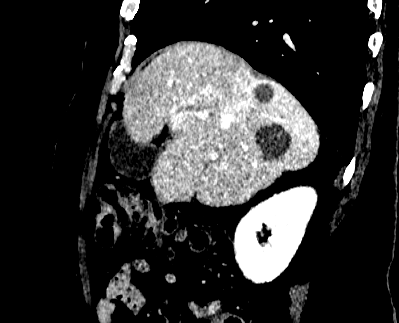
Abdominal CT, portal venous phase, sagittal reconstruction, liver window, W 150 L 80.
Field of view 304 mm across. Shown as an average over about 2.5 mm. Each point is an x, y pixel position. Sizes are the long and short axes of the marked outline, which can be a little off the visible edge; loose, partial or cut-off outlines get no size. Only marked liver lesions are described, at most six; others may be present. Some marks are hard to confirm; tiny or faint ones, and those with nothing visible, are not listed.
- Findings: Two marked liver lesions are seen on this plane. (1) Rounded hypoattenuating lesion, 29 x 27 mm, in the right liver lobe, posteriorly, at (273, 141). (2) Rounded hypoattenuating, poorly enhancing lesion, 16 x 15 mm, in the right hepatic lobe, toward the back, at (263, 93).
- Appearance: Lesion 1 is hypoattenuating to the liver parenchyma by about 80 HU (40 versus 120 HU). Its margin is well defined.
- Impression: Two liver lesions in the right lobe, the largest 2.9 cm on this plane.